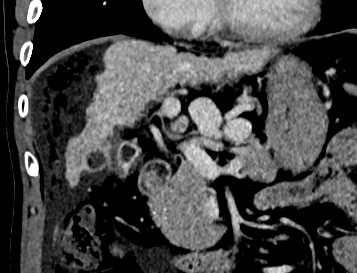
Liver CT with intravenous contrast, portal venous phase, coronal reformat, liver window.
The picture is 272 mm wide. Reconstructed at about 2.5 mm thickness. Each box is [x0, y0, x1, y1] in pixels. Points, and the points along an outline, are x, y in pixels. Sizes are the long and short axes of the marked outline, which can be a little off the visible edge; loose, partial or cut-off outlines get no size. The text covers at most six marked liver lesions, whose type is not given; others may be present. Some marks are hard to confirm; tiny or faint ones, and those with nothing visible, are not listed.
On this image: This plane shows a hypoattenuating lesion in the right liver lobe, about 15 by 13 mm. It measures about 30 HU against about 95 HU in the liver around it. It is well defined. Location on the image: [87, 151, 105, 168].
Conclusion: Hypoattenuating lesion in the right liver lobe, up to 1.5 cm here.